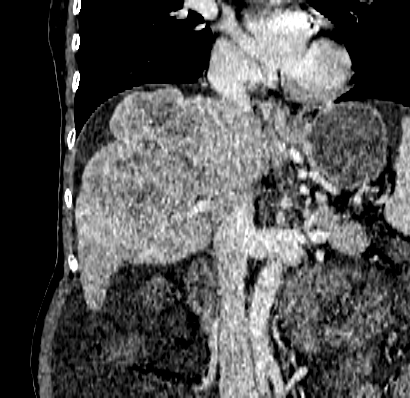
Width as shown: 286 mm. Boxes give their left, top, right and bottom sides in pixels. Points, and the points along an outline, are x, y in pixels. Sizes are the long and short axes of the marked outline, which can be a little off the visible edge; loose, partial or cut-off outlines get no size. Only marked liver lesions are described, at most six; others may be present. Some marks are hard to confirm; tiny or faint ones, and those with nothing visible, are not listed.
Portal venous abdominal CT, coronal reformat, narrow liver window (level 80, width 200 HU).
One marked liver lesion appears as at least three separate parts on this plane. (1a) Large lobulated heterogeneously enhancing part, mostly in the right hepatic lobe, at (167, 121). (1b) Hypoattenuating part in the right hepatic lobe, at (142, 206). (1c) Hypoattenuating part in the right liver lobe, at (118, 162). Part 1a ranges from about 45 to 120 HU. It could be a cluster of lesions or two adjacent lesions that have merged.